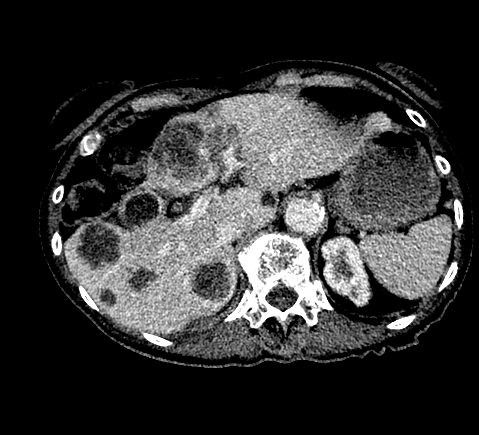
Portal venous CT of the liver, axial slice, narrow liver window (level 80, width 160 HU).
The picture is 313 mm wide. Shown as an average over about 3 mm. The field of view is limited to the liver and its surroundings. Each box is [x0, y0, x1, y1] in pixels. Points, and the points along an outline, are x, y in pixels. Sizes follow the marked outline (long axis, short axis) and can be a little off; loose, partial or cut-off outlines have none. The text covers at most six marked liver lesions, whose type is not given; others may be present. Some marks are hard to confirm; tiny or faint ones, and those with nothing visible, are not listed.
{"findings": "This slice shows seven marked areas, which belong to six liver lesions. (1a) Hypoattenuating part, in the liver, at (185, 148). (2) Round hypoattenuating lesion, 30 x 27 mm, in the right liver lobe, within [77, 224, 119, 267]. (3) Rounded hypoattenuating lesion, 27 x 27 mm, mainly in the right lobe, within [191, 261, 230, 299]. (4) 18 x 16 mm round poorly enhancing, hypoattenuating lesion in the right hepatic lobe, toward the back, within [128, 267, 154, 290]. (5) 11 x 10 mm round hypoattenuating lesion in the right hepatic lobe, toward the back, within [100, 290, 115, 305]. (6) Hypoattenuating lesion, 10 x 9 mm, in the liver, within [262, 192, 274, 204].", "appearance": "Part 1a measures about 55 HU against about 95 HU in the liver around it. It is partially enhancing, ranging from about 25 to 95 HU.", "impression": "Multiple liver lesions. All are hypoattenuating to the liver."}